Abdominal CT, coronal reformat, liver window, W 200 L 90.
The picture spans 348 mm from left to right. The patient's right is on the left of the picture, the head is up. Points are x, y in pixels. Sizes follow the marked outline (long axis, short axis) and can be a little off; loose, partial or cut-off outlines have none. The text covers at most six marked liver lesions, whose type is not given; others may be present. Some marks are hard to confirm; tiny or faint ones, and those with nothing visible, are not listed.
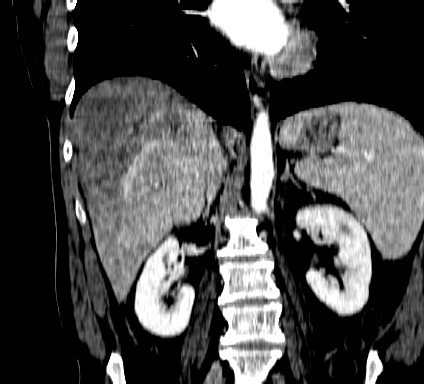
On this image: This plane shows at least two marked areas that join into one lesion outside it. (1a) Large hypoattenuating part in the right lobe, at (104, 157). (1b) Hypoattenuating part, in the right hepatic lobe, at (170, 123).